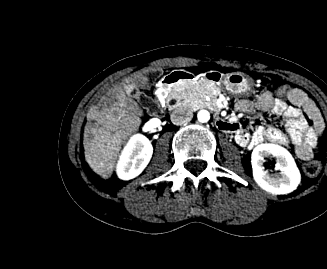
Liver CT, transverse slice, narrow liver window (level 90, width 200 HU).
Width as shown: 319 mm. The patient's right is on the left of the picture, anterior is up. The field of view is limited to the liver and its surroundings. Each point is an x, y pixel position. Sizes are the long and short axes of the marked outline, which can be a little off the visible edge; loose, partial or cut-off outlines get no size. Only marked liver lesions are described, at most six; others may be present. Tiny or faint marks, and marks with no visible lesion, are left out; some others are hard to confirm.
{"findings": "This slice shows at least two marked liver lesions. (1) Hypoattenuating focal lesion in the right liver lobe, anteriorly, at (112, 99). This slice passes near its lower end. (2) Hypoattenuating lesion, 0.6 cm, in the right liver lobe, at (89, 136). Lesion 2 is too small to characterize.", "appearance": "Lesion 1 measures about 70 HU against about 90 HU in the liver around it.", "impression": "Multiple liver lesions in the right lobe."}